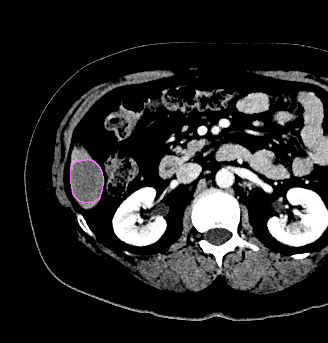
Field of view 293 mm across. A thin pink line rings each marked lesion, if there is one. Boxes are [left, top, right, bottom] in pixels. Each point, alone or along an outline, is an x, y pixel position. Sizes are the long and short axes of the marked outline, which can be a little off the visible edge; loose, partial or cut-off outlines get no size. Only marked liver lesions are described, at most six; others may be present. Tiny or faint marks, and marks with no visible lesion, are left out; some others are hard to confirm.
Portal venous abdominal CT, axial image, liver window.
Findings: A lesion is seen in the right lobe; it measures about 38 by 29 mm on this slice.
Impression: Lesion in the right lobe, up to 3.8 cm here.